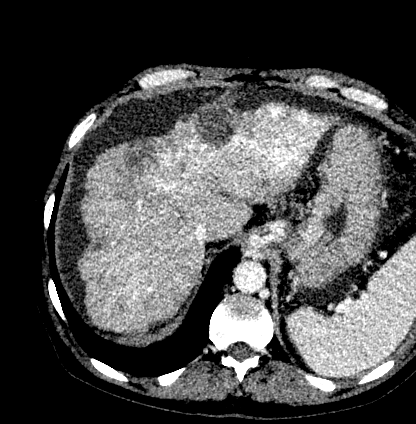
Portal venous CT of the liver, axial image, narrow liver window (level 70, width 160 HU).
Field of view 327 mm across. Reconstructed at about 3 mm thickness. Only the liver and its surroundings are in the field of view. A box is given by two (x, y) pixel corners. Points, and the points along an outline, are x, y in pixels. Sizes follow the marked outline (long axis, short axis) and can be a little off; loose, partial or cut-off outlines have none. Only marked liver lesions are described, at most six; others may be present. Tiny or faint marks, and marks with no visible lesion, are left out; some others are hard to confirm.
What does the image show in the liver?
There is a rounded hypoattenuating, poorly enhancing mass in the left liver lobe, measuring about 3.3 x 3.1 cm.
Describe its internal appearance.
Its attenuation is about 45 HU; the adjacent liver is about 100 HU.
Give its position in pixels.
Location on the image: (194, 106)-(233, 146).